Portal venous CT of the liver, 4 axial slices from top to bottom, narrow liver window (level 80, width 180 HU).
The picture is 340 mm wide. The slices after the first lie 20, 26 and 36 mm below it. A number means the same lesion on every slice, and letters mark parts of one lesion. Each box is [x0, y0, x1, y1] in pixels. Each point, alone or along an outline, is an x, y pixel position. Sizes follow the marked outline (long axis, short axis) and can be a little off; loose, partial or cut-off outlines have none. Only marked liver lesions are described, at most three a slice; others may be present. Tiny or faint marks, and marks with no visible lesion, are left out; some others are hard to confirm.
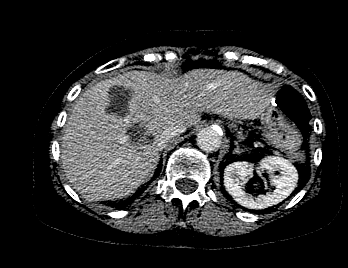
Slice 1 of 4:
Two focal liver lesions are marked on this slice. (1) Rounded hypoattenuating lesion, 3.3 x 2.9 cm, mainly in the right lobe, within [105, 85, 132, 116]. (2) 2.8 x 2.4 cm hypoattenuating, poorly enhancing lesion mostly in the right hepatic lobe, within [127, 122, 153, 145]. Lesion 1 measures about 35 HU against about 95 HU in the liver around it. Its margin is well defined.
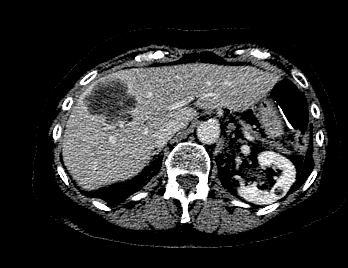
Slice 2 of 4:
(1) A hypoattenuating, poorly enhancing mass lesion is seen mainly in the right lobe; it measures about 5.2 x 4.2 cm on this slice. It measures about 40 HU against about 95 HU in the liver around it. Its bounding box is [84, 79, 136, 123].
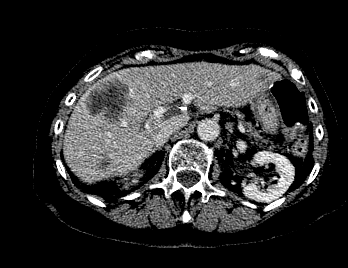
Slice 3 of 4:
Three focal liver lesions are marked on this slice. (1) Rounded hypoattenuating, poorly enhancing lesion, 4.5 x 4.2 cm, mostly in the right hepatic lobe, within [85, 79, 130, 122]. (3) 1.2 x 1.1 cm hypoattenuating focal lesion in the left liver lobe, within [258, 74, 268, 84]. (4) Hypoattenuating, poorly enhancing lesion, in the right hepatic lobe, at (104, 162). This slice passes near its upper end. Lesion 1's attenuation is about 45 HU; the adjacent liver is about 90 HU.
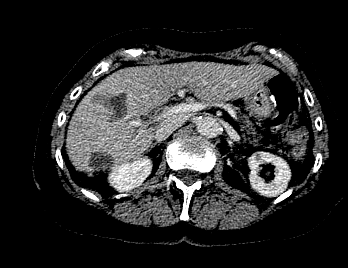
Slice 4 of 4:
Two focal liver lesions are marked on this slice. (1) Lobulated hypoattenuating, poorly enhancing mass, 3.6 x 2.9 cm overall, in the right lobe, toward the front, within [93, 93, 126, 120]. (4) 2.5 x 1.9 cm oval hypoattenuating, poorly enhancing focal lesion in the right liver lobe, within [89, 152, 113, 170]. Lesion 1 is hypoattenuating to the liver parenchyma by about 45 HU (50 versus 95 HU). It may consist of adjoining lesions.
Impression: Four marked liver lesions are seen on these slices in both lobes. The largest spans 53 mm transverse, 44 mm anteroposterior and 49 mm craniocaudal, volume about 48 mL.